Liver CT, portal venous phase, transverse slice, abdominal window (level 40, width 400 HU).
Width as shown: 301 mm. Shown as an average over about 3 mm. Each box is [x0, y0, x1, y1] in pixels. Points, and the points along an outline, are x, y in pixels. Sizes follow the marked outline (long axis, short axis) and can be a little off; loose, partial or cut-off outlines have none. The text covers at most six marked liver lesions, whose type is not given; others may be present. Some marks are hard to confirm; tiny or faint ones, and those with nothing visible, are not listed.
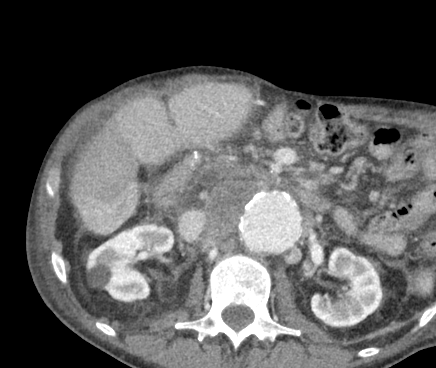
{"findings": "Hypoattenuating lesion in the right liver lobe, about 4.7 x 3.9 cm.", "appearance": "Its attenuation is about 90 HU; the adjacent liver is about 110 HU.", "position": "110,133 118,136 129,146 131,153 132,174 125,188 115,199 111,201 104,201 82,190 77,182 76,170 83,152 103,136.", "impression": "Hypoattenuating lesion in the right liver lobe, 4.7 cm on this slice."}